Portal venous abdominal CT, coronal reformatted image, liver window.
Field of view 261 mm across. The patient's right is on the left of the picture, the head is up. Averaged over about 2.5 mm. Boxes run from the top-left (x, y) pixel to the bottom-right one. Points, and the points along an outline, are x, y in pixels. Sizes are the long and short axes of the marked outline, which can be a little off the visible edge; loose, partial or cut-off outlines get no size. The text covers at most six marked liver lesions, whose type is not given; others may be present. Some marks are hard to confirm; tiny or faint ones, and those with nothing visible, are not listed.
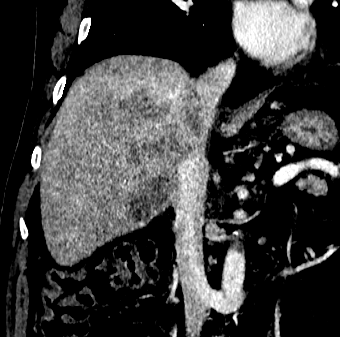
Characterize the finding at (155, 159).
Large hypoattenuating lesion mainly in the right lobe. It measures about 65 HU against about 95 HU in the liver around it. It is partially enhancing, ranging from about 30 to 100 HU. It could be a cluster of lesions or two adjacent lesions that have merged.
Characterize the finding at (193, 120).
Hypoattenuating lesion in the liver, about 2.4 x 1.3 cm. Its attenuation is about 65 HU; the adjacent liver is about 100 HU.
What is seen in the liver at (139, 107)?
Ovoid hypoattenuating mass in the right lobe, about 3.8 x 2.8 cm. Its attenuation is about 70 HU; the adjacent liver is about 100 HU.